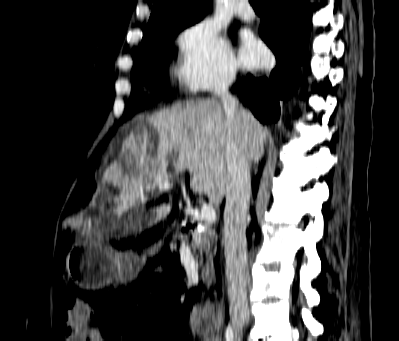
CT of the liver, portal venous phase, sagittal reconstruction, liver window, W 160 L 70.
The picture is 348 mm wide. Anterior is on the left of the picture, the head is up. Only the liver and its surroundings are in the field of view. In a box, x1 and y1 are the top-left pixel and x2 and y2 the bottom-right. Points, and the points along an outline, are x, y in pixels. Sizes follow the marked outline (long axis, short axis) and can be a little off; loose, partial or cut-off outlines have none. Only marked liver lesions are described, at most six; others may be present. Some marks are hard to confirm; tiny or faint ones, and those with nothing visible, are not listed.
This plane shows three marked areas that join into one lesion outside it. (1a) Large poorly enhancing, hypoattenuating part in the left lobe, subcapsular, at (102, 217). (1b) Lobulated hypoattenuating part in the left liver lobe, at (141, 163). (1c) Hypoattenuating, poorly enhancing part, in the left liver lobe, at (171, 158). Part 1a measures about 35 HU against about 80 HU in the liver around it. It could be a cluster of lesions or two adjacent lesions that have merged.